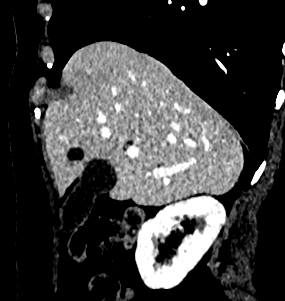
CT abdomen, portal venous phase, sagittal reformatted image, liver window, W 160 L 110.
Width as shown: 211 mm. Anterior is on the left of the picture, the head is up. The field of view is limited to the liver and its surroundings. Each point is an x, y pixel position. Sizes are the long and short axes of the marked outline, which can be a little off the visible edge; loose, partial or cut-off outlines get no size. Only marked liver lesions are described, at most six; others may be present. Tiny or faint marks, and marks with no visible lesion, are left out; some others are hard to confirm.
Description: A hypoattenuating lesion is seen in the liver; it measures about 13 x 11 mm on this plane. It is well circumscribed. It lies at (76, 154).
IMPRESSION: Hypoattenuating lesion in the liver, 1.3 cm on this plane.